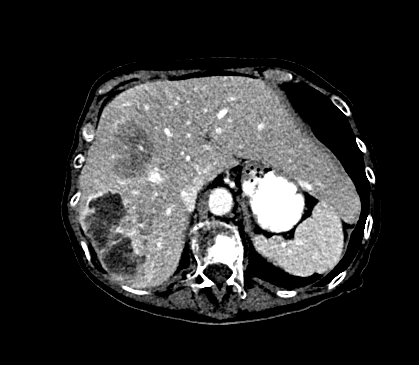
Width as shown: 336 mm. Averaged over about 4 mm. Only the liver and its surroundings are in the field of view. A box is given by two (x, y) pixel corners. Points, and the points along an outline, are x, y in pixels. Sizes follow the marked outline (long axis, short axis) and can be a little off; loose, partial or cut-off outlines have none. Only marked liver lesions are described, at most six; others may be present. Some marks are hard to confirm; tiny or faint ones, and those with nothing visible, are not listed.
CT of the liver, transverse slice, liver window, W 200 L 110.
On this image: There are three marked areas on this slice; they are parts of two liver lesions. (1a) Hypoattenuating part, 7.0 x 3.8 cm, in the right lobe, within (84, 193)-(145, 277). (2) Hypoattenuating mass lesion, mostly in the right hepatic lobe, at (134, 161). This slice passes near its upper end. (1b) Hypoattenuating part, in the right hepatic lobe, at (140, 219). Part 1a is hypoattenuating to the liver parenchyma by about 75 HU (60 versus 135 HU). Its attenuation is heterogeneous, from about 35 to 145 HU.
Summary: Multiple liver lesions in the right lobe, up to 7.0 cm here. All are hypoattenuating to the liver.